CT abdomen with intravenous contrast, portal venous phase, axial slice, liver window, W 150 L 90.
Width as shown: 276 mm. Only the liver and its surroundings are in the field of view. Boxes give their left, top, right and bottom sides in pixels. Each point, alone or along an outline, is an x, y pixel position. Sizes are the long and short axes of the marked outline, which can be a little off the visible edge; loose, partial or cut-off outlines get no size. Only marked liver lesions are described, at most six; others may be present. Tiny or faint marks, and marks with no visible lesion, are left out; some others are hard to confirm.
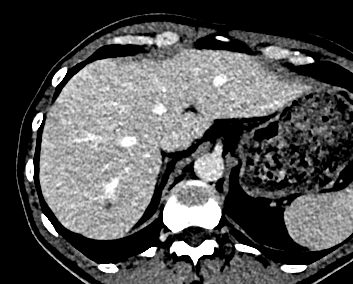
Hypoattenuating lesion in the right liver lobe, posteriorly. It is larger on the slices above. It lies at (108, 205).